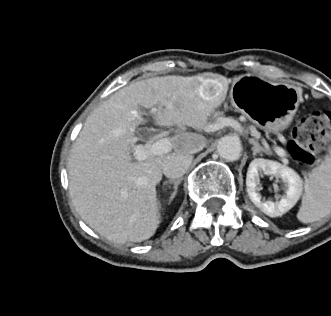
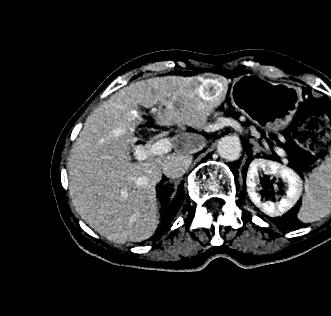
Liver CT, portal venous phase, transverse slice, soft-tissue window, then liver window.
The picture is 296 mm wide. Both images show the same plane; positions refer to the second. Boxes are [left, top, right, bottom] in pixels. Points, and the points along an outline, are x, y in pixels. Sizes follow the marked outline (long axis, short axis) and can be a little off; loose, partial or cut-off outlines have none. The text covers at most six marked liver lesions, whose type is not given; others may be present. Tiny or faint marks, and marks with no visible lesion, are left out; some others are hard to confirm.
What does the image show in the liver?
At least three marked liver lesions are seen on this slice. (1) Oval hypoattenuating lesion, 28 by 18 mm, in the liver, within [172, 133, 202, 152]. (2) Almost isoattenuating lesion in the left lobe, at (208, 90). (3) Slightly hypoattenuating lesion, in the left lobe, subcapsular, at (210, 76).
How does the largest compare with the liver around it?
Lesion 1 is hypoattenuating to the liver parenchyma by about 20 HU (75 versus 95 HU).